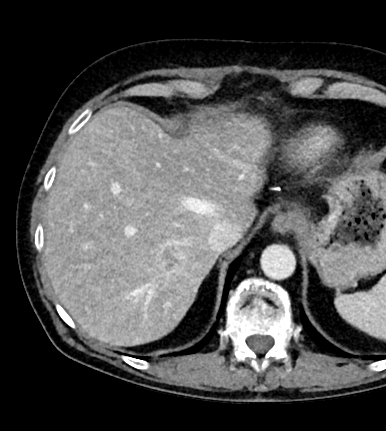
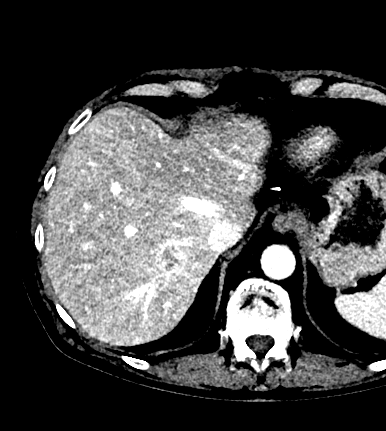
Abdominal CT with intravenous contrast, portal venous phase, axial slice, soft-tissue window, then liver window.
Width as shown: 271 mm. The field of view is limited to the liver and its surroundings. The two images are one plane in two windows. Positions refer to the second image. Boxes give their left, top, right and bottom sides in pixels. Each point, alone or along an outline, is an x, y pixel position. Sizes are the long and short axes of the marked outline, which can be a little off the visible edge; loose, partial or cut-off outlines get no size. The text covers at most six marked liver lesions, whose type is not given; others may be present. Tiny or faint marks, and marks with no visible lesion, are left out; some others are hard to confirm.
There is a lesion in the right lobe. Position: (169, 258).